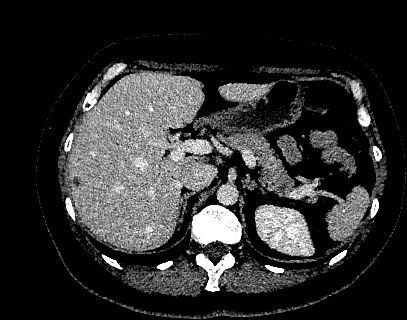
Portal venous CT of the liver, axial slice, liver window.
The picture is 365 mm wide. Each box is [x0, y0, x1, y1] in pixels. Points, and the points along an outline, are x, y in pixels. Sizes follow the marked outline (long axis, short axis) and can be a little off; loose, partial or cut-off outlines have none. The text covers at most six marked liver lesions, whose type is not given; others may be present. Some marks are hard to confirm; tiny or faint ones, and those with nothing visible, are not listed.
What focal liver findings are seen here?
Hypoattenuating focal lesion in the right lobe, about 8 mm. It is too small to characterize.
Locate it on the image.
Its bounding box is [72, 178, 80, 185].